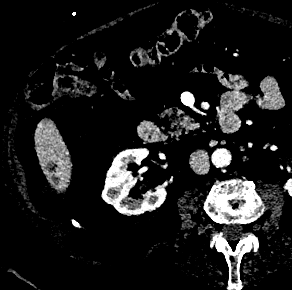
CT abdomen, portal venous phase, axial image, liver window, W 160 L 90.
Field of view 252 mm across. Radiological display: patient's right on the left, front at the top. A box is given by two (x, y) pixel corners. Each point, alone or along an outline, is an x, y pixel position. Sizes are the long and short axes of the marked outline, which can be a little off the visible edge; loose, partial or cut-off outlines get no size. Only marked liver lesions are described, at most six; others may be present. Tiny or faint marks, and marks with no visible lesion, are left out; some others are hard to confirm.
Two focal liver lesions are marked on this slice. (1) Round poorly enhancing, hypoattenuating focal lesion, 1.1 x 1.0 cm, in the right liver lobe, within (45, 161)-(57, 171). (2) Hypoattenuating lesion, 0.6 cm, in the right lobe, within (52, 176)-(58, 181). At this size, lesion 2 is too small to characterize. Lesion 1 measures about 55 HU against about 105 HU in the liver around it.